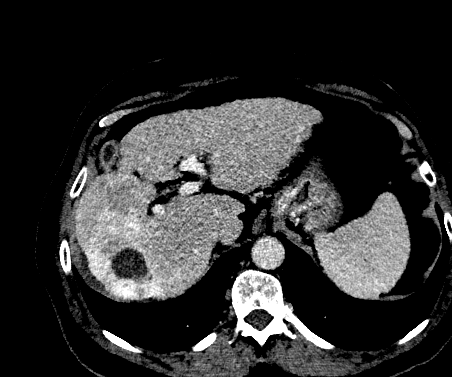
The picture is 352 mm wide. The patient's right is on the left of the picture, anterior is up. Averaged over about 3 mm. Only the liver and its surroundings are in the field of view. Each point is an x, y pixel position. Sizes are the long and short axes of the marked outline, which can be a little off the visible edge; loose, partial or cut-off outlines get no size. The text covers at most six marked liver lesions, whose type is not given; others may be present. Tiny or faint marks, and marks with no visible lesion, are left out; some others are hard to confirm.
Portal venous abdominal CT, axial slice, liver window.
Description: Two focal liver lesions are marked on this slice. (1) Hypoattenuating mass lesion, 30 x 24 mm, in the right liver lobe, toward the back, at (128, 264). (2) Rounded mildly hypoattenuating focal lesion, 27 x 24 mm, in the right hepatic lobe, at (121, 197). Lesion 1's attenuation is about 25 HU; the adjacent liver is about 120 HU. It is well circumscribed.
Summary: Two liver lesions in the right lobe, the largest 3.0 cm on this slice.